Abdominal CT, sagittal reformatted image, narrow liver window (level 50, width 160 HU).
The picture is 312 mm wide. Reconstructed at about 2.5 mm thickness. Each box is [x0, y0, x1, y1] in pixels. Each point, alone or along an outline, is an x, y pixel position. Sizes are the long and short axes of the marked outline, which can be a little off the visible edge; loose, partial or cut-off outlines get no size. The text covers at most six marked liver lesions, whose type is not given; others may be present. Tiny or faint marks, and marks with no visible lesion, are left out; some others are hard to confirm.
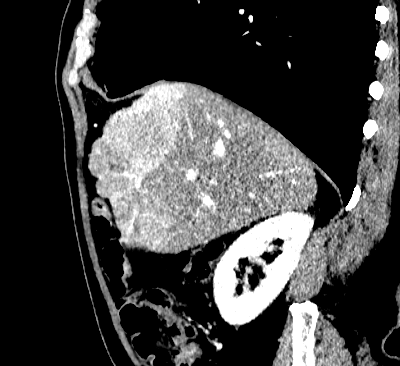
{"findings": "This plane shows two marked liver lesions. (1) Large nearly isoattenuating lesion in the liver, at (142, 136). (2) Slightly hyperattenuating focal lesion, in the liver, at (154, 228).", "appearance": "Lesion 1 measures about 90 HU against about 85 HU in the liver around it. Its outline is notched, as when neighboring lesions touch.", "impression": "Two liver lesions on this plane."}